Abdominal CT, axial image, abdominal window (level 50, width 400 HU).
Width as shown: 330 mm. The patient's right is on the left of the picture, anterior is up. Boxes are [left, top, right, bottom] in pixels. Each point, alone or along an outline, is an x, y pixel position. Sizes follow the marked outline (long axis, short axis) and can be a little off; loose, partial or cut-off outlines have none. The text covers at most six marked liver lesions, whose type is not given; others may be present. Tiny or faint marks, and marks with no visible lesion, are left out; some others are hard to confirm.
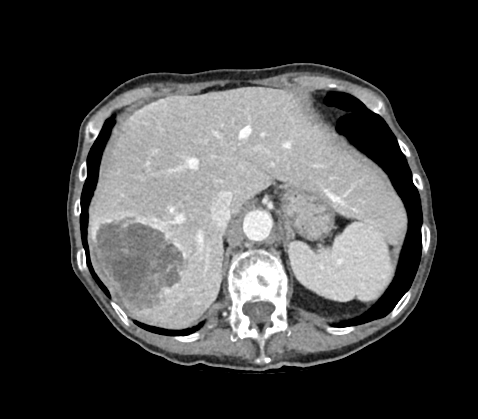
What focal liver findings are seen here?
A hypoattenuating mass lesion is seen in the right lobe; it measures about 66 x 54 mm on this slice.
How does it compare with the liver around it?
It measures about 50 HU against about 145 HU in the liver around it. Its attenuation is heterogeneous, from about 25 to 90 HU.
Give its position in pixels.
Its bounding box is [96, 221, 184, 306].